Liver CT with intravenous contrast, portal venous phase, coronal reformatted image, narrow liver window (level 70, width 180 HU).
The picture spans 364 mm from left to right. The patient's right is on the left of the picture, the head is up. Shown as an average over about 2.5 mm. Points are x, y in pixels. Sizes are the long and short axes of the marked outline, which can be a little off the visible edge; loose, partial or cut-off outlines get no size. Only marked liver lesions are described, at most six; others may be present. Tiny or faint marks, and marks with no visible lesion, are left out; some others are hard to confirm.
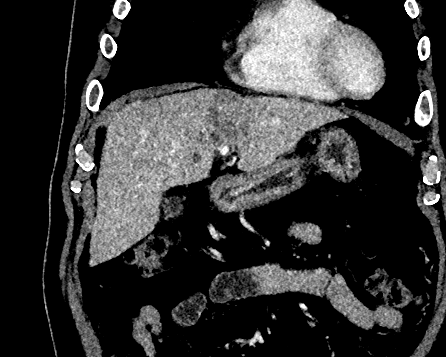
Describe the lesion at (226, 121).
Mildly hypoattenuating lesion in the left liver lobe. It is hypoattenuating to the liver parenchyma by about 15 HU (70 versus 85 HU).
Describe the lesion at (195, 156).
Rounded hypoattenuating lesion in the left hepatic lobe, about 1.0 x 0.9 cm. It is hypoattenuating to the liver parenchyma by about 50 HU (40 versus 90 HU).